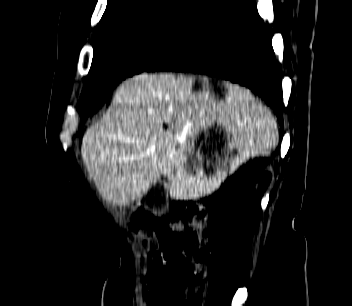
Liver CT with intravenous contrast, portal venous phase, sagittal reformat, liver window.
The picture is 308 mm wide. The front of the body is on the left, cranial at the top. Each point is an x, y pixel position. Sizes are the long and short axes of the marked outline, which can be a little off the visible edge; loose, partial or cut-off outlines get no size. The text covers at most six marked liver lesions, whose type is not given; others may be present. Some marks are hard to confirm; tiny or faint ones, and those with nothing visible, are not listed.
- Findings: This plane shows three marked liver lesions. (1) 5.1 x 4.5 cm hypoattenuating mass lesion in the right hepatic lobe, at (210, 151). (2) Lobulated hypoattenuating mass lesion in the right liver lobe, subcapsular, 3.2 x 1.8 cm overall, at (216, 86). (3) 0.6 cm hypoattenuating lesion in the right hepatic lobe, at (165, 125). At this size, lesion 3 is too small to characterize.
- Appearance: Lesion 1 measures about 60 HU against about 120 HU in the liver around it. It is partially enhancing, ranging from about 20 to 95 HU.
- Impression: Three liver lesions in the right lobe, the largest 5.1 cm on this plane. All are hypoattenuating to the liver.